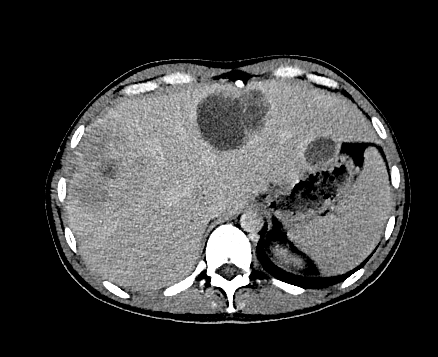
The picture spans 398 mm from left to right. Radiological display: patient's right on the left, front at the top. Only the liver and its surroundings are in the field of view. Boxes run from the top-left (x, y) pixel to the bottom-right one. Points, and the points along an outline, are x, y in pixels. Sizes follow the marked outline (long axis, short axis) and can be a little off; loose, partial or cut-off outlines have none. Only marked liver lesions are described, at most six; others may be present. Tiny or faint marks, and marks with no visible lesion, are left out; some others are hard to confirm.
Abdominal CT, axial image, liver window.
Findings: There are at least four marked areas on this slice; they are parts of at least three liver lesions. (1) 68 by 56 mm hypoattenuating mass lesion in the left liver lobe, within (197, 89) to (268, 150). (2) Ovoid hypoattenuating mass lesion, 31 by 23 mm, in the left hepatic lobe, within (305, 138) to (335, 165). (3a) Rounded hypoattenuating part in the right lobe, at (109, 169). (3b) Slightly hypoattenuating part in the right hepatic lobe, at (94, 199). Lesion 1 measures about 35 HU against about 80 HU in the liver around it.
Impression: Multiple liver lesions in both lobes, up to 6.8 cm here. All are hypoattenuating to the liver.